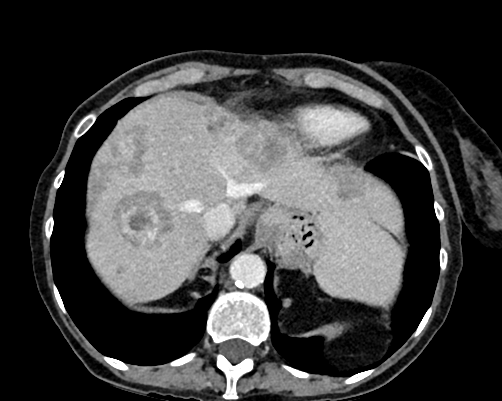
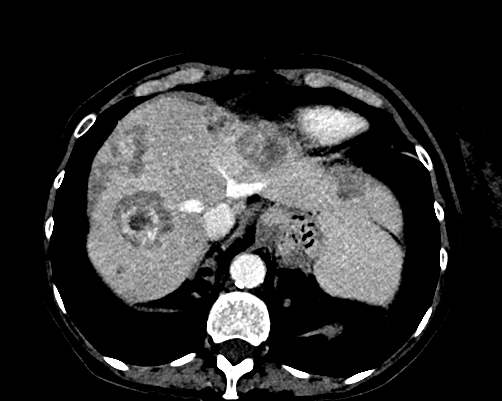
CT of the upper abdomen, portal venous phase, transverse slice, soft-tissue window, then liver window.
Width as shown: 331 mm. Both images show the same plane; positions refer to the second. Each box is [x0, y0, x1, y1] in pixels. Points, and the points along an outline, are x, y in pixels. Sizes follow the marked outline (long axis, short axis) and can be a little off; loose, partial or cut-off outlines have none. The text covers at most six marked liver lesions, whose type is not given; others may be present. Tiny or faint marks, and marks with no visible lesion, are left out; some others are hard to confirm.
Description: This slice shows five marked areas, which belong to four liver lesions. (1) Large hypoattenuating mass in the left hepatic lobe, at (265, 148). (2a) Round hypoattenuating part, 41 x 38 mm, in the liver, outline 137,191 157,193 162,198 164,205 171,212 173,217 173,227 171,231 163,235 159,243 153,247 133,246 128,243 124,239 113,217 113,212 118,201 124,196. (2b) Lobulated hypoattenuating part in the liver, at (123, 155). (3) Ovoid hypoattenuating mass lesion in the left hepatic lobe, subcapsular, at (349, 183). It is larger on the slices below. (4) Hypoattenuating lesion, 3 mm, in the right hepatic lobe, within [118, 268, 121, 272]. Lesion 4 is too small to characterize. Lesion 1 is hypoattenuating to the liver parenchyma by about 30 HU (95 versus 125 HU). It enhances unevenly, from about 65 to 125 HU. Its outline is notched, as when neighboring lesions touch.
Conclusion: Multiple liver lesions in both lobes. All are hypoattenuating to the liver.